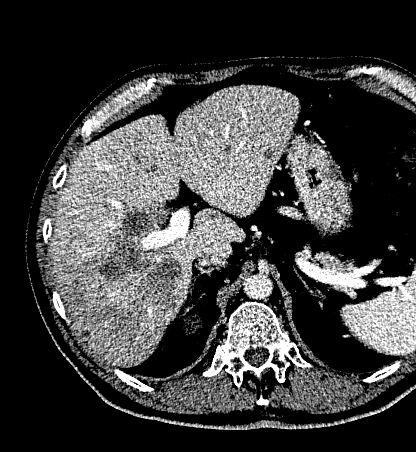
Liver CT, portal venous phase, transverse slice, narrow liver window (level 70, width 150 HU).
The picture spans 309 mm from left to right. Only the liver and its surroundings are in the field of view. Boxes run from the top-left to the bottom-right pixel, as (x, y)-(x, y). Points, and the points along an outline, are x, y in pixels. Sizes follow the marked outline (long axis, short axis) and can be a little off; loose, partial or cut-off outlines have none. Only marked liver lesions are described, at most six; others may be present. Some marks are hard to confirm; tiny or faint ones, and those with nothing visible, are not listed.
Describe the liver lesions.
Four marked liver lesions are seen on this slice. (1) Hypoattenuating, poorly enhancing mass, 78 by 38 mm overall, mainly in the right lobe, outline (158, 207) (163, 215) (139, 240) (139, 245) (146, 254) (150, 268) (165, 258) (178, 262) (180, 274) (173, 285) (174, 307) (166, 305) (162, 294) (148, 283) (143, 271) (110, 279) (99, 270) (101, 261) (115, 248) (125, 215) (134, 211) (150, 213). (2) Hypoattenuating lesion, in the liver, at (138, 158). (3) Hypoattenuating lesion, 6 mm, in the left liver lobe, outline (267, 150) (272, 152) (272, 155) (270, 157) (265, 156) (265, 152). (4) Hypoattenuating lesion, 4 mm, in the right liver lobe, toward the back, outline (85, 331) (88, 332) (87, 335) (84, 335) (83, 333). At this size, lesions 3 and 4 are too small to characterize.
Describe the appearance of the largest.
Lesion 1 measures about 55 HU against about 90 HU in the liver around it. Its outline is notched, as when neighboring lesions touch.